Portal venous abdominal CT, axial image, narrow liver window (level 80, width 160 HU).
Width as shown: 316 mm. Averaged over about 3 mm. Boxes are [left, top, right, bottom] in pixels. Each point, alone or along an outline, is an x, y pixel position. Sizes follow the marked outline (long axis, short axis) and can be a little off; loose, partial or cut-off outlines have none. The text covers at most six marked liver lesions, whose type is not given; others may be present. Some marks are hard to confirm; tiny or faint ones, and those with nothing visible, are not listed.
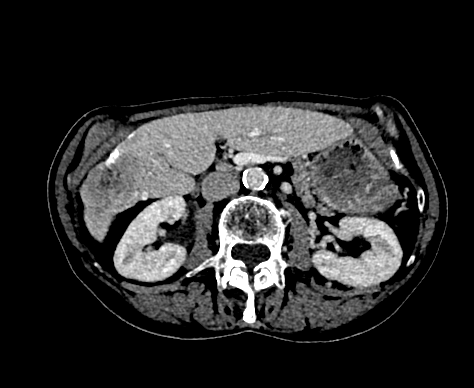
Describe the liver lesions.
This slice shows a faintly hypoattenuating mass in the right liver lobe, about 4.1 x 2.8 cm.
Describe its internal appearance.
It measures about 75 HU against about 90 HU in the liver around it.
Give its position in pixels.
Its edge follows 120,155 129,155 137,162 136,191 129,198 115,198 106,207 100,208 87,196 87,183 97,170 107,165.